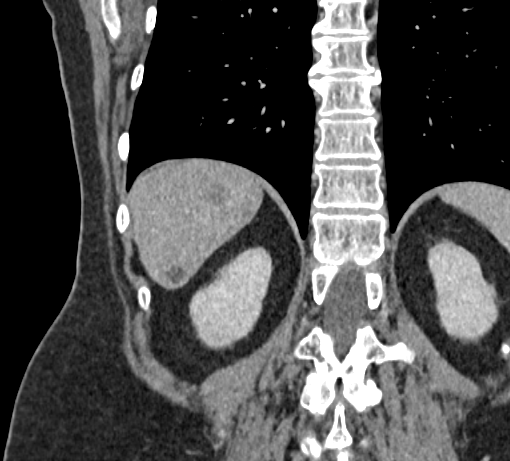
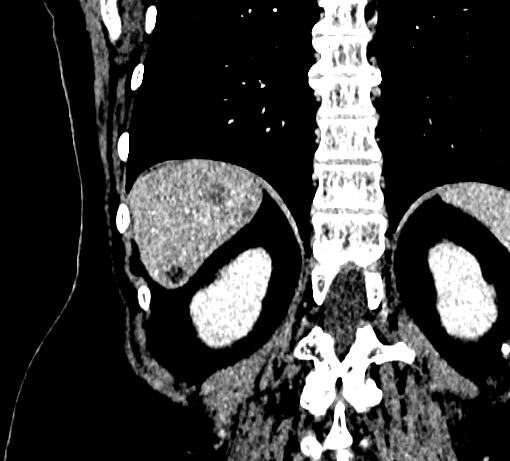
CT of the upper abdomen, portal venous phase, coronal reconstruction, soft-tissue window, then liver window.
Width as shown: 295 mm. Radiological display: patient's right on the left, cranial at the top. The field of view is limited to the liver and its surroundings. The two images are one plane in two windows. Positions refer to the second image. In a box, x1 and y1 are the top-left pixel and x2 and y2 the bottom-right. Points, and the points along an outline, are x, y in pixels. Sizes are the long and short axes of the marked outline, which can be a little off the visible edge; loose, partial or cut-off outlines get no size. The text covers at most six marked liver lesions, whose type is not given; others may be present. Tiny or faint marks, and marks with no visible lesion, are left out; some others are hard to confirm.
This plane shows two marked liver lesions. (1) Round poorly enhancing, hypoattenuating focal lesion, 1.4 x 1.3 cm, in the right liver lobe, outline 213,183 219,183 226,190 227,196 223,203 219,205 215,205 205,198 207,188. (2) 1.2 x 1.0 cm hypoattenuating focal lesion in the right hepatic lobe, outline 173,266 179,266 185,271 185,276 178,282 169,282 165,276 166,271. Lesion 1 is hypoattenuating to the liver parenchyma by about 35 HU (50 versus 85 HU).